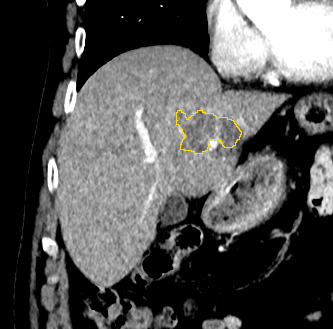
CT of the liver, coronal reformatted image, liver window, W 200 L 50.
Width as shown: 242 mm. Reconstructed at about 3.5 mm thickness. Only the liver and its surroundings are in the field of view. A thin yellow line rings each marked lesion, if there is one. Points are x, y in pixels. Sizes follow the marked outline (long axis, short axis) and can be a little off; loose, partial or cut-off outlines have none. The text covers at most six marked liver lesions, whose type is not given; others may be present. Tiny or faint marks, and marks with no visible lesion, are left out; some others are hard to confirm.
There is a lobulated hypoattenuating mass in the liver, measuring about 4.8 x 3.0 cm overall. It measures about 50 HU against about 70 HU in the liver around it. It may consist of adjoining lesions.